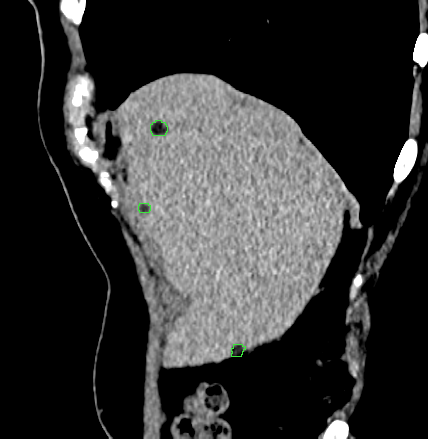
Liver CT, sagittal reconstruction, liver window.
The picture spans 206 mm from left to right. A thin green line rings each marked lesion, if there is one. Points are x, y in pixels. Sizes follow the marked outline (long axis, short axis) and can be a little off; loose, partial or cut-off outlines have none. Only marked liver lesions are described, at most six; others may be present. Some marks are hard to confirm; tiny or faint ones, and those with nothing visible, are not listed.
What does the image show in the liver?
Three marked liver lesions are seen on this plane. (1) Hypoattenuating lesion, 8 mm, in the right hepatic lobe, at (158, 128). (2) Hypoattenuating lesion, 7 mm, in the right lobe, at (237, 351). (3) Hypoattenuating focal lesion, 5 mm, in the right liver lobe, anteriorly, at (143, 207). At this size, all are too small to characterize.